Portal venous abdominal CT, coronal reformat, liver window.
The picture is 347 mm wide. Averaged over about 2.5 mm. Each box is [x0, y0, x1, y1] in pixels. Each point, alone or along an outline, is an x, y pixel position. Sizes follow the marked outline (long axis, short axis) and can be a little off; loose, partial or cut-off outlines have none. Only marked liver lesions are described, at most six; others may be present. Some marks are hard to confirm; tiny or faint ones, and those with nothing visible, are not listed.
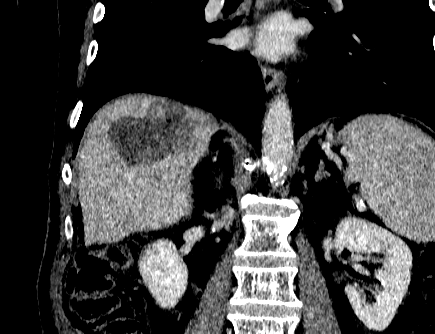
On this image: A poorly enhancing, hypoattenuating mass lesion is seen in the right lobe; it measures about 73 by 46 mm on this plane. Its attenuation is about 40 HU; the adjacent liver is about 80 HU. It lies within [108, 103, 198, 165].
IMPRESSION: Poorly enhancing, hypoattenuating mass lesion in the right lobe, 7.3 cm on this plane.